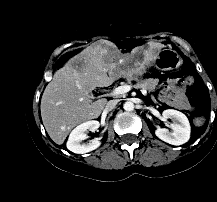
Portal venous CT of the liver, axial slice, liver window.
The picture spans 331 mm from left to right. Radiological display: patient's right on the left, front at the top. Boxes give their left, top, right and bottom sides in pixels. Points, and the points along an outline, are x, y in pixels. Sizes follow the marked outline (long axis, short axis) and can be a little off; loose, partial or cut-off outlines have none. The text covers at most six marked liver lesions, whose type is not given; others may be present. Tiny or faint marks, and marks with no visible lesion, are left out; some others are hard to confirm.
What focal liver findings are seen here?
This slice shows two marked areas that join into one lesion outside it. (1a) Large hypoattenuating part mostly in the left hepatic lobe, at (120, 64). (1b) 25 x 24 mm rounded hypoattenuating part in the liver, outline (81, 56) (82, 56) (84, 58) (85, 66) (82, 71) (77, 71) (72, 67) (70, 63) (73, 59) (77, 58) (78, 57) (80, 57).
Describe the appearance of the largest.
Part 1a is hypoattenuating to the liver parenchyma by about 20 HU (70 versus 90 HU). It could be a cluster of lesions or two adjacent lesions that have merged.